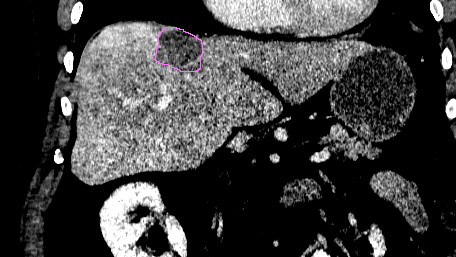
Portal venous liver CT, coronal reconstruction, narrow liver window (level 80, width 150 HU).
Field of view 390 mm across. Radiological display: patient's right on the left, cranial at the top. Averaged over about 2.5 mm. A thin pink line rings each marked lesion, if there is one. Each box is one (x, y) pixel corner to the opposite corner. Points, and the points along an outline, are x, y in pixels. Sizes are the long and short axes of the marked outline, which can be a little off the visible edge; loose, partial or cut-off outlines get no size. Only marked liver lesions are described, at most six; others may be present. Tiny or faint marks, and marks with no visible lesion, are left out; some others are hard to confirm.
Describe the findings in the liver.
This plane shows a hypoattenuating, poorly enhancing lesion in the liver, abutting the liver capsule, about 45 by 36 mm.
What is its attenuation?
It is hypoattenuating to the liver parenchyma by about 40 HU (50 versus 90 HU).